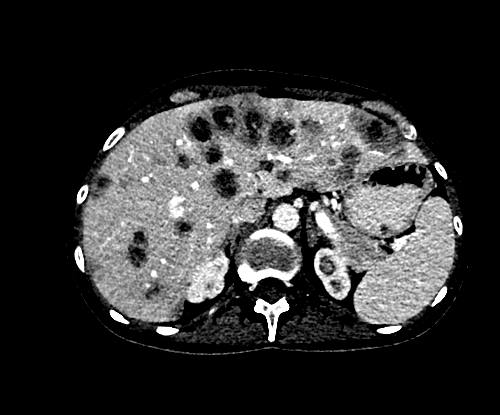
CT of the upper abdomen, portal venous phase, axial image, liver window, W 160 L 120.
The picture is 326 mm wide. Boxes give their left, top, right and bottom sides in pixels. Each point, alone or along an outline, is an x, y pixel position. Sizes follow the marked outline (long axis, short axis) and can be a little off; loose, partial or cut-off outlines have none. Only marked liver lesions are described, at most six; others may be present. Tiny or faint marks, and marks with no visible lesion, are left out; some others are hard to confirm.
Description: There are 13 marked areas on this slice; they are parts of seven liver lesions. (1a) Large lobulated hypoattenuating part, mainly in the left lobe, at (253, 122). (2) Hypoattenuating lesion, 43 by 21 mm, in the left lobe, outline (358, 110) (366, 111) (372, 114) (378, 122) (388, 123) (391, 128) (395, 130) (398, 136) (397, 146) (404, 153) (399, 157) (395, 157) (382, 151) (367, 147) (361, 141) (351, 121) (352, 114). (1b) 26 by 14 mm hypoattenuating part in the liver, outline (351, 145) (358, 148) (360, 152) (359, 160) (352, 169) (351, 179) (345, 182) (338, 181) (334, 177) (333, 173) (340, 164) (340, 153) (343, 148). (3a) Hypoattenuating part, 24 by 14 mm, in the right hepatic lobe, outline (138, 231) (141, 231) (146, 237) (147, 259) (142, 265) (135, 267) (128, 261) (126, 252) (134, 234). (1c) Oval poorly enhancing, hypoattenuating part, 20 by 16 mm, in the liver, outline (220, 169) (227, 169) (235, 176) (237, 191) (230, 198) (221, 196) (213, 184) (214, 175). (1d) 14 by 12 mm hypoattenuating part in the left lobe, outline (308, 119) (317, 122) (319, 125) (319, 132) (312, 138) (307, 137) (298, 126) (302, 121). Part 1a's attenuation is about 80 HU; the adjacent liver is about 145 HU. It is partially enhancing. It may consist of adjoining lesions.
Conclusion: Multiple liver lesions in both lobes. All are hypoattenuating to the liver.